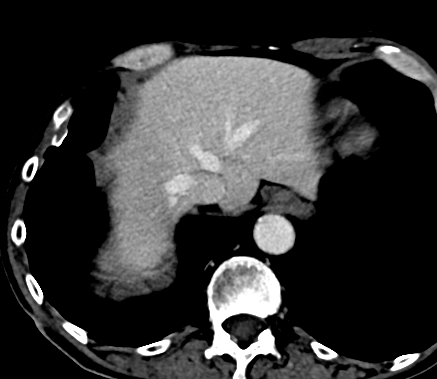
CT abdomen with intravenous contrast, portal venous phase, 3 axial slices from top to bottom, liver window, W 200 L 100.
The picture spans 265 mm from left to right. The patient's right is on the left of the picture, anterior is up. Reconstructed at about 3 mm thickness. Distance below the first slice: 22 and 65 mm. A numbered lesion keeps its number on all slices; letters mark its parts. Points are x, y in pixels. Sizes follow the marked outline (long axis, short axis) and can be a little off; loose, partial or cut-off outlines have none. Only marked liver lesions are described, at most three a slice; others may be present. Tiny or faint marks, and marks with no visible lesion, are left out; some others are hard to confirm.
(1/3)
No liver lesion is outlined on this slice.
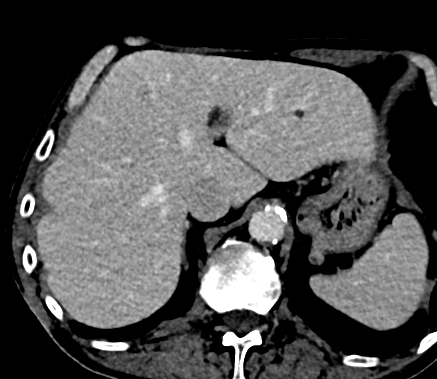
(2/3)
(1) There is a hypoattenuating lesion in the left lobe, measuring about 0.5 cm. At this size it is too small to characterize. Location on the image: (299, 113).
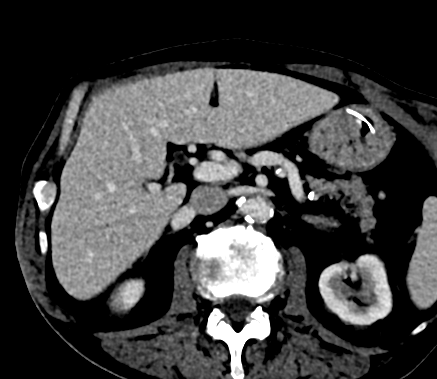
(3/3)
No focal liver lesion is marked on this slice.
Impression: These slices show one marked liver lesion in the left lobe.